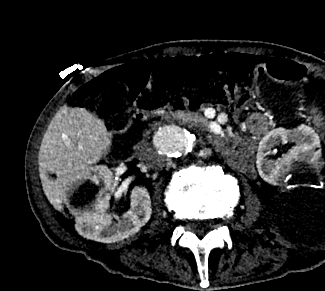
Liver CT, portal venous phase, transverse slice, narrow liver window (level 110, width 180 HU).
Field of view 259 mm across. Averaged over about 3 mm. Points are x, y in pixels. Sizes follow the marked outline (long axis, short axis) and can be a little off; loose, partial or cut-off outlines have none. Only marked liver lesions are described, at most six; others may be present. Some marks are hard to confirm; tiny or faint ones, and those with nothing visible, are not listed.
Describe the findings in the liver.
A hypoattenuating lesion is seen in the right hepatic lobe; it measures about 8 x 6 mm on this slice.
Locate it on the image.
Location on the image: (51, 175).